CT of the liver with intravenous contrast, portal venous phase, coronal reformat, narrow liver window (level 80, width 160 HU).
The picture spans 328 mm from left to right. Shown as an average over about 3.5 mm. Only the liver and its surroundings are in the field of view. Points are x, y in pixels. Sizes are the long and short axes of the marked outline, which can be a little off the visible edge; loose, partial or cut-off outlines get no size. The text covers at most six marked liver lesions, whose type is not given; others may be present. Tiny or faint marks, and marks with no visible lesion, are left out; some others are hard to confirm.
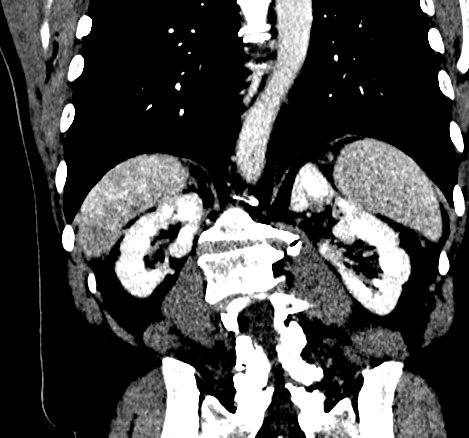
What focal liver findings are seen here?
This plane shows a mildly hypoattenuating lesion in the right hepatic lobe, about 2.7 x 2.3 cm.
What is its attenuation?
It is hypoattenuating to the liver parenchyma by about 15 HU (85 versus 100 HU).